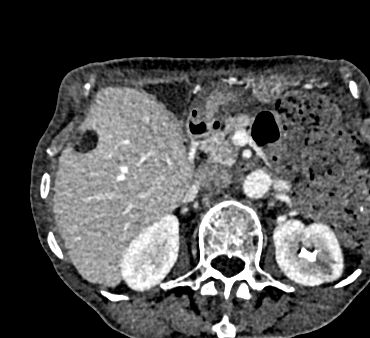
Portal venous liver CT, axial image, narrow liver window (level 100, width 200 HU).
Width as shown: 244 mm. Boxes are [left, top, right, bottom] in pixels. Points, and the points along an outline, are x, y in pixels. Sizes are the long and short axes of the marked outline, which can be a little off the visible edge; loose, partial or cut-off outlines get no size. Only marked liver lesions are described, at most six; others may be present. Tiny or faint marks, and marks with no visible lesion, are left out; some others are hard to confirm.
- Findings: There is a hypoattenuating lesion in the right lobe, measuring about 1.9 x 1.4 cm.
- Appearance: It is hypoattenuating to the liver parenchyma by about 95 HU (35 versus 130 HU). Its margin is well defined.
- Position: Its bounding box is [69, 130, 96, 152].
- Impression: Hypoattenuating lesion, 1.9 cm, in the right lobe.